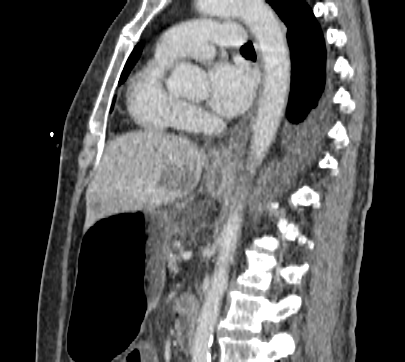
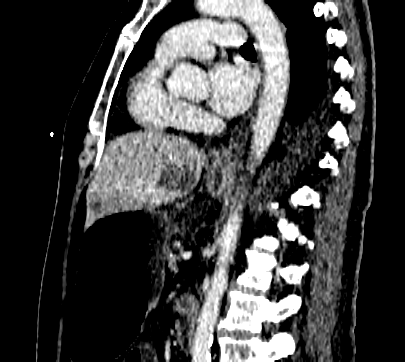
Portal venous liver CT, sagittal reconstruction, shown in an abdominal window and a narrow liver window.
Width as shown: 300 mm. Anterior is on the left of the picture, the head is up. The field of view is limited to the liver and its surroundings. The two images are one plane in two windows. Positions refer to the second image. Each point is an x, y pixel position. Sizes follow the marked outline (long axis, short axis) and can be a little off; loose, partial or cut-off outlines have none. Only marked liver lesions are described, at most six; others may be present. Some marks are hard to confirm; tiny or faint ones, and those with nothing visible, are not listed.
On this image: This plane shows two marked liver lesions. (1) 28 x 21 mm hypoattenuating, poorly enhancing lesion in the left hepatic lobe, at (176, 178). (2) 7 mm hypoattenuating focal lesion in the left hepatic lobe, at (95, 206). Lesion 1's attenuation is about 50 HU; the adjacent liver is about 100 HU.
Impression: Multiple liver lesions in the left lobe, up to 2.8 cm here.